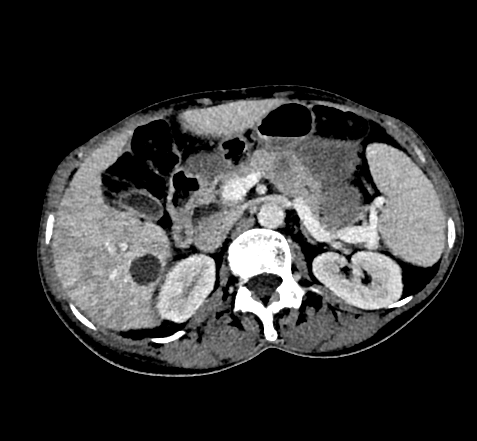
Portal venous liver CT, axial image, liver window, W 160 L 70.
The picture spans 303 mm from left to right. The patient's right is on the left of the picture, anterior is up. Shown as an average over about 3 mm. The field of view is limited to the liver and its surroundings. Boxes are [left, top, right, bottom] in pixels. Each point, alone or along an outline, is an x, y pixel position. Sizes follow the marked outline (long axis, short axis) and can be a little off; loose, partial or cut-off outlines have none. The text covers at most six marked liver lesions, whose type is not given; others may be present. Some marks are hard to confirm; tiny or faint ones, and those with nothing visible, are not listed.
FINDINGS: There is a hypoattenuating focal lesion in the right liver lobe, measuring about 21 x 19 mm. Its attenuation is about 25 HU; the adjacent liver is about 95 HU. It is well circumscribed. Its edge follows 145,255 156,257 159,261 160,271 156,279 152,282 148,284 139,284 133,279 130,273 130,267 135,259.
Summary: Hypoattenuating focal lesion in the right liver lobe, 2.1 cm on this slice.